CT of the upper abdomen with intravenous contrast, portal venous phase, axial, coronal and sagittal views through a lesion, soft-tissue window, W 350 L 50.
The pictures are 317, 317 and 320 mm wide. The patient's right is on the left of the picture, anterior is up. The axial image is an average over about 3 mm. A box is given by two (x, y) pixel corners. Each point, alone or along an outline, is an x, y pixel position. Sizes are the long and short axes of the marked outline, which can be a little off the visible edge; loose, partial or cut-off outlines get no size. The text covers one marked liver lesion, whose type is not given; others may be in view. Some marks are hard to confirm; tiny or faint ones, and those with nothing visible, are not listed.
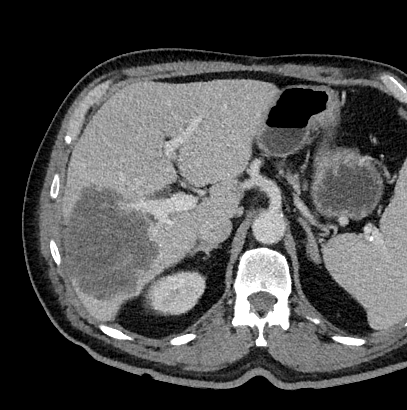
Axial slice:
A hypoattenuating mass is seen in the right liver lobe; it measures about 90 by 74 mm on this slice. It measures about 30 HU against about 95 HU in the liver around it. Location on the image: (61, 185)-(157, 299).
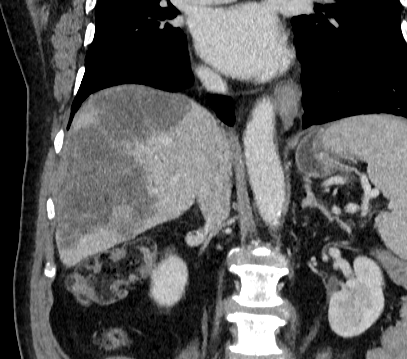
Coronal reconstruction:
151 by 90 mm overall. Location on the image: (57, 86)-(189, 248).
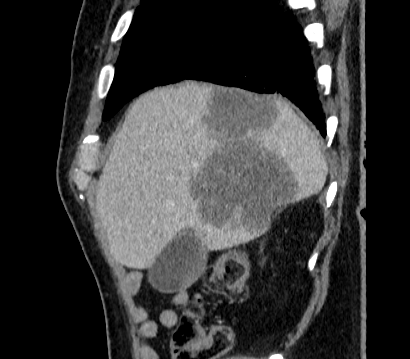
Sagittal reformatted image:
It lies at (240, 186).
Impression: Hypoattenuating mass in the right liver lobe.